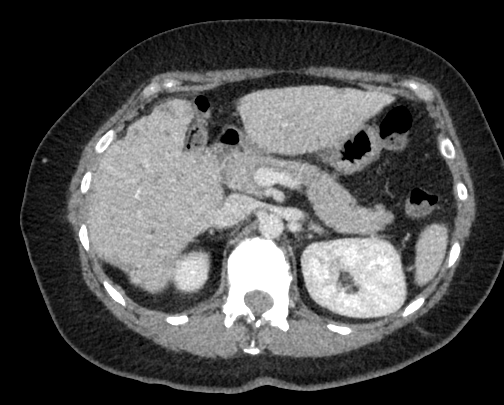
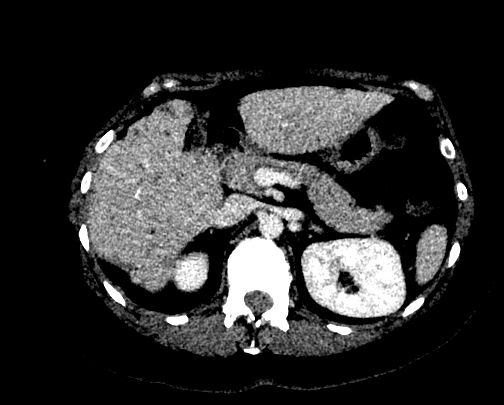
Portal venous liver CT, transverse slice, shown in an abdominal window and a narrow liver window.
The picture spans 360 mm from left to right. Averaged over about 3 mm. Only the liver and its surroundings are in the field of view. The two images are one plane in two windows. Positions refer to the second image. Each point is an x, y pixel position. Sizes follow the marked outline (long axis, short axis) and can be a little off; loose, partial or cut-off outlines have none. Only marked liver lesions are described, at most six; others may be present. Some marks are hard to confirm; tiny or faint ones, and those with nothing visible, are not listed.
Description: This slice shows a hypoattenuating lesion in the liver, about 0.3 cm. At this size it is too small to characterize. It lies at (167, 133).
Summary: Hypoattenuating lesion in the liver, 3 mm on this slice.